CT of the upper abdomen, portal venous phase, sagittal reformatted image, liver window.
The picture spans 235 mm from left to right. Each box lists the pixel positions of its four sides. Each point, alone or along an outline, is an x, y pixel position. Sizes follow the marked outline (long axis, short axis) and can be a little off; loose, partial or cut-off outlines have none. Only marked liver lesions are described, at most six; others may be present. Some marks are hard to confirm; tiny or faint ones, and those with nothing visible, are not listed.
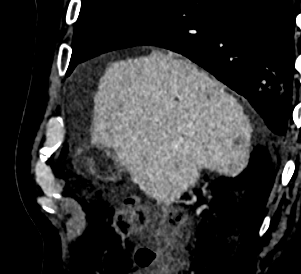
FINDINGS: At least two marked liver lesions are seen on this plane. (1) Hypoattenuating lesion, 0.9 x 0.7 cm, in the right liver lobe, toward the back, outline (238, 137) (242, 138) (243, 144) (234, 144) (233, 140). (2) 0.4 cm hypoattenuating lesion in the right liver lobe, outline (175, 97) (177, 97) (178, 100) (175, 100). Both are too small to characterize.
Impression: Multiple liver lesions in the right lobe, up to 9 mm here.